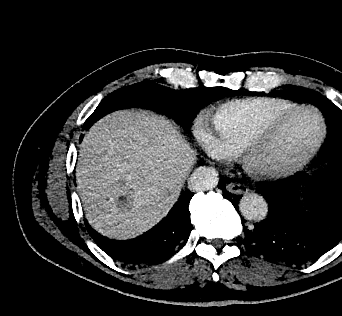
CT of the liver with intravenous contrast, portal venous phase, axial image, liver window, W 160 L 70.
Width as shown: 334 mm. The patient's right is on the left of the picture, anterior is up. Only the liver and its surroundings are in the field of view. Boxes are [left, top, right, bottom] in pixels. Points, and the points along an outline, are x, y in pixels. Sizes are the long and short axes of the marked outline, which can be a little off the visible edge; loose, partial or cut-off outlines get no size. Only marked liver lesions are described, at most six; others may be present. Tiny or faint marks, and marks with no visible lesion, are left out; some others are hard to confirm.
{"findings": "Rounded hypoattenuating lesion in the right hepatic lobe, about 1.7 x 1.6 cm.", "appearance": "It is hypoattenuating to the liver parenchyma by about 25 HU (60 versus 85 HU).", "position": "[117, 195, 132, 211].", "impression": "Rounded hypoattenuating lesion in the right hepatic lobe, 1.7 cm on this slice."}